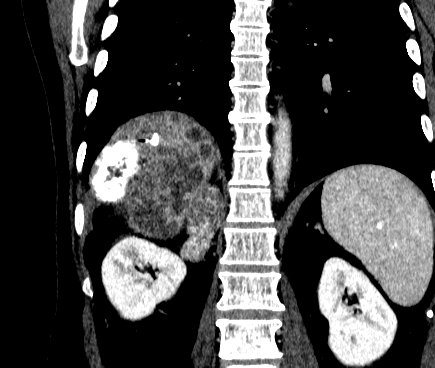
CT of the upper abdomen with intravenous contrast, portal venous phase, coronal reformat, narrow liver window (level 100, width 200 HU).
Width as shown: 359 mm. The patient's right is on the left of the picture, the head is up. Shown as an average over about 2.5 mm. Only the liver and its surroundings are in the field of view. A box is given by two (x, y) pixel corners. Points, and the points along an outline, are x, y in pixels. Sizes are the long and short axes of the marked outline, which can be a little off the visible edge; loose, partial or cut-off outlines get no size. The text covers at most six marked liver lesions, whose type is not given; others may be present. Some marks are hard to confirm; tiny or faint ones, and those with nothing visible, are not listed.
Large heterogeneous mass lesion in the right liver lobe. It contains markedly hyperattenuating material (over 300 HU) at (111, 156). Location on the image: (156, 162).